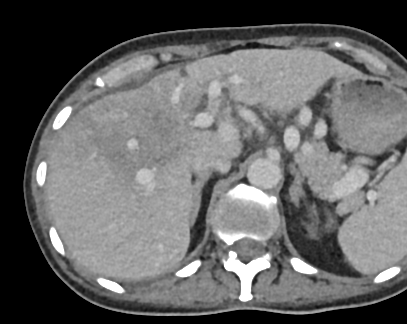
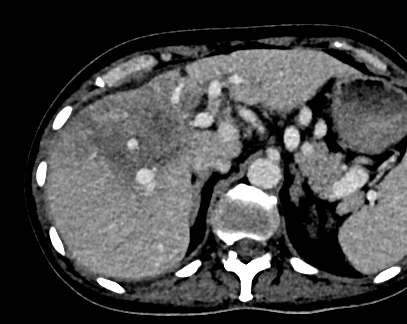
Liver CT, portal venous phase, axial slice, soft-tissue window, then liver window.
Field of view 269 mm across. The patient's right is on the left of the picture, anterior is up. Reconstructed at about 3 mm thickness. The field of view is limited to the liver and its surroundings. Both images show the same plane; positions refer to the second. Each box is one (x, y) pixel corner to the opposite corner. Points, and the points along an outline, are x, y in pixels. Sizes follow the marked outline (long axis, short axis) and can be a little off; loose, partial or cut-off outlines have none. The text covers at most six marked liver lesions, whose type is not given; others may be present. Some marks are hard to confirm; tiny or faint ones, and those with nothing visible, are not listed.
{"findings": "There is a large hypoattenuating mass lesion mainly in the right lobe.", "appearance": "It measures about 75 HU against about 95 HU in the liver around it.", "position": "(146, 128).", "impression": "Large hypoattenuating mass lesion mainly in the right lobe on this slice."}